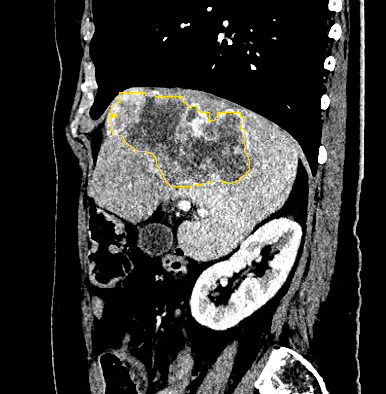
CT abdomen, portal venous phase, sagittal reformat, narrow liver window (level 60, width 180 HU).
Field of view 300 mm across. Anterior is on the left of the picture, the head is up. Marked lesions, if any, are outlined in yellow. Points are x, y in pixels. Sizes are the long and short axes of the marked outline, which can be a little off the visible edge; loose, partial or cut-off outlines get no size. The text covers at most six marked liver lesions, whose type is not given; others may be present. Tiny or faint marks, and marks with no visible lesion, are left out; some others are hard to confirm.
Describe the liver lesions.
A lobulated hypoattenuating mass is seen in the liver; it measures about 117 x 63 mm overall on this plane.
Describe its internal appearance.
It is hypoattenuating to the liver parenchyma by about 35 HU (50 versus 85 HU). It enhances only in part, measuring from about 15 to 115 HU. Its outline is notched, as when neighboring lesions touch.